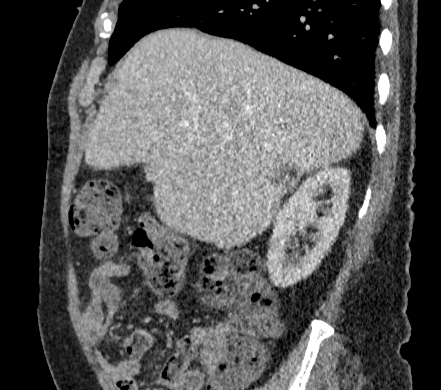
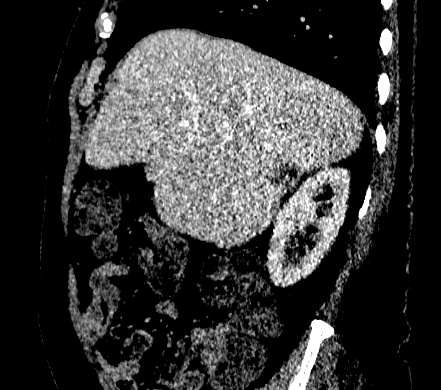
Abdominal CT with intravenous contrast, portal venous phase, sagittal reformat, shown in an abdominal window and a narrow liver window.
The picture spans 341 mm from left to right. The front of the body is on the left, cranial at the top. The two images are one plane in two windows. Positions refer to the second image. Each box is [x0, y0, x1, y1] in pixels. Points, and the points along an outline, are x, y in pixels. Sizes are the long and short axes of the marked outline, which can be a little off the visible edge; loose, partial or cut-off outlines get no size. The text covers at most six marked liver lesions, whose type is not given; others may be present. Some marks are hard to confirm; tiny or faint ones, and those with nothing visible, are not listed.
Findings: There is a hypoattenuating focal lesion in the right hepatic lobe, posteriorly, measuring about 2.2 x 1.8 cm. Its attenuation is about 40 HU; the adjacent liver is about 110 HU. Outline: 280,163 287,163 296,168 296,179 288,185 276,185 272,183 272,171 276,165.
Summary: Hypoattenuating focal lesion, 2.2 cm, in the right hepatic lobe.